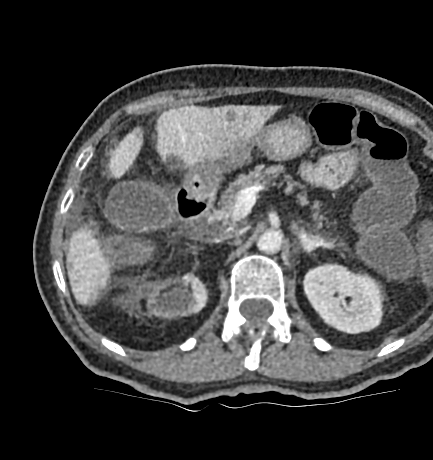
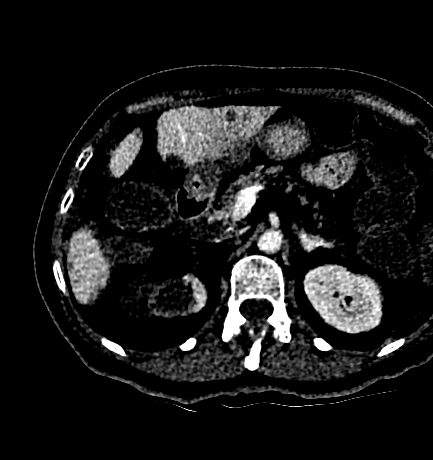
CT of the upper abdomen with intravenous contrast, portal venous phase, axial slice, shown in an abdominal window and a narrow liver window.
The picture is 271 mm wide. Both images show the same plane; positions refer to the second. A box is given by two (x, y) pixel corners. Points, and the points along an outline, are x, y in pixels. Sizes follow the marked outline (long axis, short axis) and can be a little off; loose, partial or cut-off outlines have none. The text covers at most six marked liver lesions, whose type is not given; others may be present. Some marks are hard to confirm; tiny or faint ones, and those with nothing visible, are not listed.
{"findings": "At least two marked liver lesions are seen on this slice. (1) 11 x 9 mm rounded hypoattenuating lesion in the liver, within (166, 154)-(182, 169). (2) Hypoattenuating lesion, 8 x 6 mm, in the left lobe, within (226, 110)-(235, 121). At this size, lesion 2 is too small to characterize.", "appearance": "Lesion 1's attenuation is about 10 HU; the adjacent liver is about 130 HU.", "impression": "Multiple liver lesions, up to 1.1 cm here."}